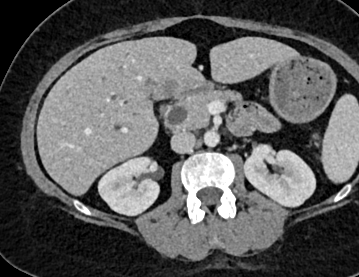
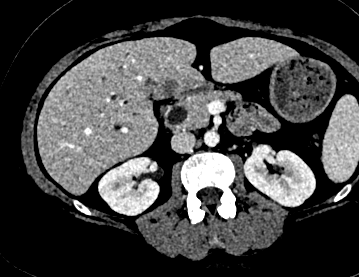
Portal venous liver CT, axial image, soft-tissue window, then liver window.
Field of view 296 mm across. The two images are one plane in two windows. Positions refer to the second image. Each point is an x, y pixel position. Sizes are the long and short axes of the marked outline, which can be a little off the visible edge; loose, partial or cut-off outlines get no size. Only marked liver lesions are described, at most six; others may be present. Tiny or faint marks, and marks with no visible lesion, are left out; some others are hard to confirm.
FINDINGS: A hypoattenuating mass lesion is seen in the liver. Its attenuation is about 65 HU; the adjacent liver is about 95 HU. Location on the image: (164, 88).
Conclusion: Hypoattenuating mass lesion in the liver on this slice.